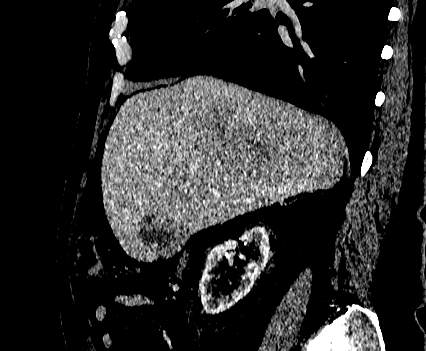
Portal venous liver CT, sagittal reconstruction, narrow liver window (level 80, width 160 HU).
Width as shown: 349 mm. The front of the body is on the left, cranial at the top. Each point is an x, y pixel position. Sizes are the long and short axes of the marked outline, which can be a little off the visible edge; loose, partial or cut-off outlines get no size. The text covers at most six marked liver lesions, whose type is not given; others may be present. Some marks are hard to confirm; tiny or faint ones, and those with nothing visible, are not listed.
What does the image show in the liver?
There is a hypoattenuating lesion in the liver, measuring about 35 x 28 mm.
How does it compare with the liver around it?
It measures about 40 HU against about 85 HU in the liver around it. It enhances only in part, measuring from about 10 to 80 HU.